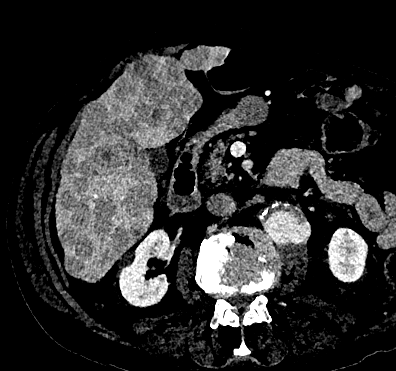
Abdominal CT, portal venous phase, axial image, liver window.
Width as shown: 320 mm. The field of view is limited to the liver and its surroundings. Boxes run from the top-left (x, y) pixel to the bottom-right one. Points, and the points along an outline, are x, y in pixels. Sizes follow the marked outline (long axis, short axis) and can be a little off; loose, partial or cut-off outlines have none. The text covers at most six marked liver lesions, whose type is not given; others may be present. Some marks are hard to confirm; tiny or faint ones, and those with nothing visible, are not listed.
One marked liver lesion appears as two separate parts on this slice. (1a) Large hypoattenuating part, mainly in the right lobe, abutting the liver capsule, at (150, 84). (1b) 2.1 x 1.5 cm ovoid hypoattenuating part in the left lobe, abutting the liver capsule, within (184, 48) to (207, 66). Part 1a measures about 75 HU against about 100 HU in the liver around it. It may consist of adjoining lesions.